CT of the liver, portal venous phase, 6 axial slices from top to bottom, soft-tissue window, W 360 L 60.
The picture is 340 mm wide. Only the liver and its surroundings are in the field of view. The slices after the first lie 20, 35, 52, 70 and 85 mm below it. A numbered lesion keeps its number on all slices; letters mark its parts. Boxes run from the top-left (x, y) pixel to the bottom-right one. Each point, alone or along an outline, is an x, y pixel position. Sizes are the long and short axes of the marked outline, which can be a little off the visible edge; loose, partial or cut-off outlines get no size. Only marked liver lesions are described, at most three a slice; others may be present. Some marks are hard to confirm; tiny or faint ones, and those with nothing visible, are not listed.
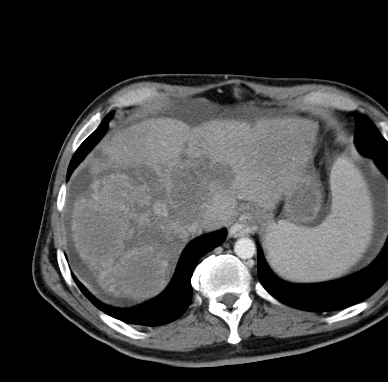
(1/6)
(1) There is a large hypoattenuating lesion in the liver. Its attenuation is about 55 HU; the adjacent liver is about 75 HU. It may consist of adjoining lesions. Location on the image: (195, 178).
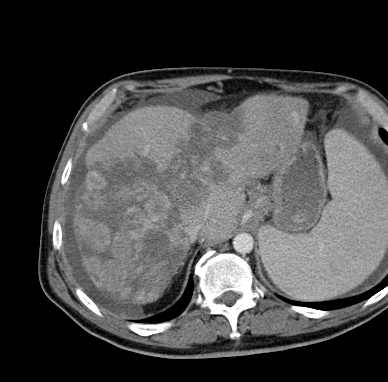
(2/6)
(1) Large hypoattenuating, poorly enhancing lesion in the liver. It is hypoattenuating to the liver parenchyma by about 30 HU (50 versus 80 HU). It could be a cluster of lesions or two adjacent lesions that have merged. Position: (102, 215).
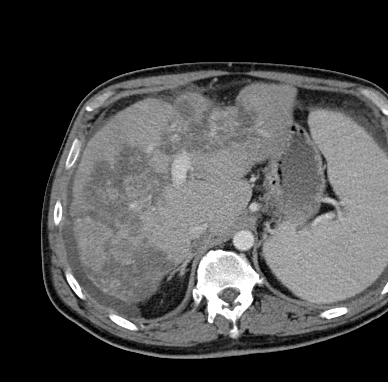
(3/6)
This slice shows two marked areas that join into one lesion outside it. (1a) Large hypoattenuating, poorly enhancing part mainly in the right lobe, at (108, 190). (1b) Large hypoattenuating part, mainly in the left lobe, at (220, 126). Part 1a measures about 50 HU against about 80 HU in the liver around it. It may consist of adjoining lesions.
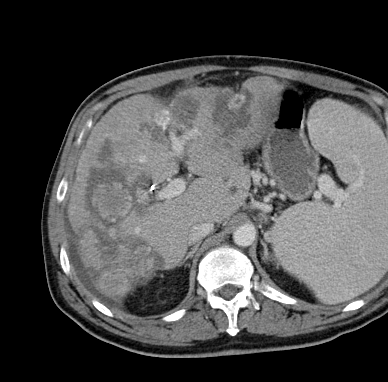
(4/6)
There are at least five marked areas on this slice; they are parts of at least three liver lesions. (1a) Hypoattenuating part, 133 x 79 mm overall, in the right lobe, within (74, 139) to (164, 290). (1b) 54 x 37 mm hypoattenuating part in the left lobe, within (212, 89) to (252, 147). (1c) 29 x 27 mm poorly enhancing, hypoattenuating part mainly in the left lobe, within (169, 93) to (199, 125). Part 1a's attenuation is about 55 HU; the adjacent liver is about 85 HU. Its outline is notched, as when neighboring lesions touch.
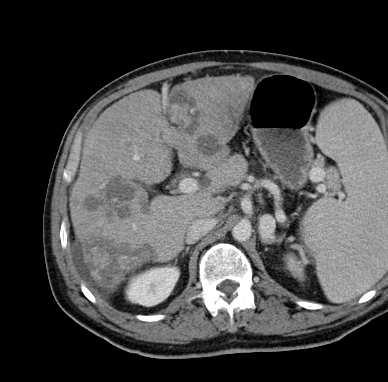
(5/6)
This slice shows at least five marked areas, which belong to at least two liver lesions. (1a) Large hypoattenuating part in the right lobe, at (104, 261). This slice passes near its lower end. (1b) Lobulated poorly enhancing, hypoattenuating part, in the right lobe, at (117, 196). It is larger on the slices above. (1c) Hypoattenuating part, mostly in the left hepatic lobe, at (182, 109). This slice passes near its lower end. Part 1a's attenuation is about 55 HU; the adjacent liver is about 85 HU. It is partially enhancing, ranging from about 15 to 85 HU.
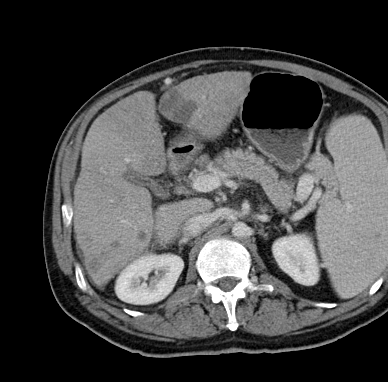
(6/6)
This slice shows four marked areas, which belong to two liver lesions. (1a) Round hypoattenuating part, mostly in the left hepatic lobe, at (179, 108). It is larger on the slices above. (2) Hypoattenuating lesion, 9 mm, in the right liver lobe, within (138, 231) to (146, 240). (1b) Hypoattenuating part in the right lobe, toward the back, at (94, 265). This slice passes near its lower end. At this size, lesion 2 is too small to characterize. Part 1a is hypoattenuating to the liver parenchyma by about 45 HU (30 versus 75 HU).
Conclusion: These slices show five marked liver lesions in both lobes.